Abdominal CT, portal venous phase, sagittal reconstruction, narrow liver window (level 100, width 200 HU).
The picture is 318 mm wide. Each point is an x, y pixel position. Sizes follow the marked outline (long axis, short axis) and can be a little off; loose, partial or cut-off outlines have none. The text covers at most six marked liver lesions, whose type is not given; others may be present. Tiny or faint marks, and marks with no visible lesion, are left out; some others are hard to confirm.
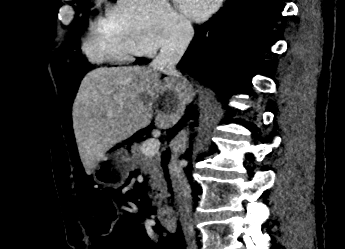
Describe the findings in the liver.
A poorly enhancing, hypoattenuating lesion is seen in the liver; it measures about 38 by 25 mm overall on this plane.
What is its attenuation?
Its attenuation is about 55 HU; the adjacent liver is about 95 HU. It could be a cluster of lesions or two adjacent lesions that have merged.